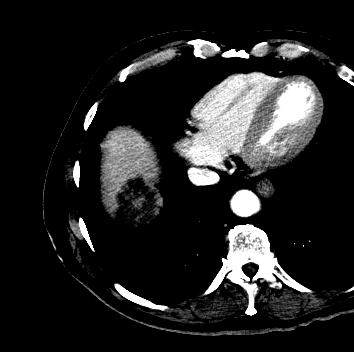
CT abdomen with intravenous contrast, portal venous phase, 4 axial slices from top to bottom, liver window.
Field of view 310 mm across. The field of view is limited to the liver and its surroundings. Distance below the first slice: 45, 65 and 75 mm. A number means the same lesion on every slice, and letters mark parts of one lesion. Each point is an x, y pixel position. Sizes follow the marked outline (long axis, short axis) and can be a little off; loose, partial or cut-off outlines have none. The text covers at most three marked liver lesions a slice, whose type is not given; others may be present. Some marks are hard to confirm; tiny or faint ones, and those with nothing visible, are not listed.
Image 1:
(1) There is a hypoattenuating mass in the right lobe, abutting the liver capsule, measuring about 44 by 38 mm. It is hypoattenuating to the liver parenchyma by about 70 HU (30 versus 100 HU).
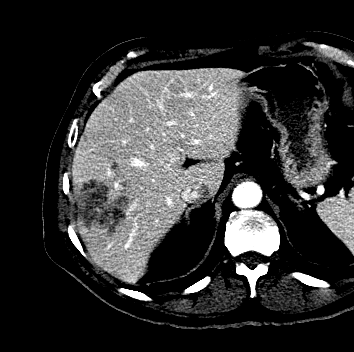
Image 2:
Two focal liver lesions are marked on this slice. (2) Hypoattenuating mass, 51 by 47 mm, in the right liver lobe, at (92, 206). (3) Hypoattenuating lesion, 4 mm, in the right lobe, at (114, 165). At this size, lesion 3 is too small to characterize. Lesion 2's attenuation is about 65 HU; the adjacent liver is about 115 HU.
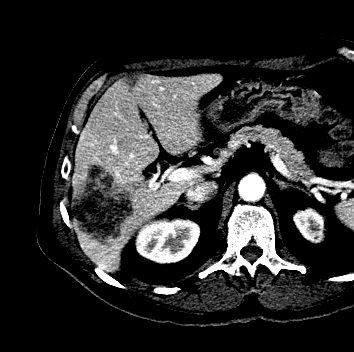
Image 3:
(2) A hypoattenuating mass is seen in the right liver lobe; it measures about 68 by 54 mm on this slice. It is hypoattenuating to the liver parenchyma by about 75 HU (45 versus 120 HU). It enhances only in part, measuring from about 20 to 85 HU.
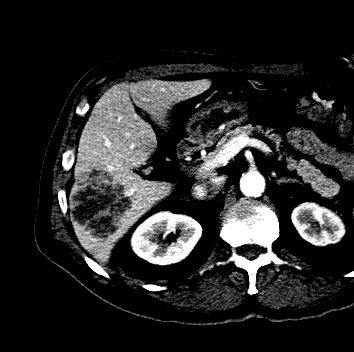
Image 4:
(2) Round hypoattenuating mass in the right hepatic lobe, about 62 by 53 mm. Its attenuation is about 55 HU; the adjacent liver is about 125 HU. It enhances only in part, measuring from about 25 to 90 HU.
Impression: These slices show three marked liver lesions in the right lobe. The largest is 5.6 x 6.9 x 7.0 cm in extent (transverse x anteroposterior x craniocaudal), about 100 mL.